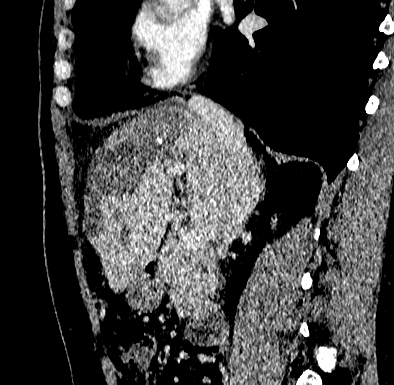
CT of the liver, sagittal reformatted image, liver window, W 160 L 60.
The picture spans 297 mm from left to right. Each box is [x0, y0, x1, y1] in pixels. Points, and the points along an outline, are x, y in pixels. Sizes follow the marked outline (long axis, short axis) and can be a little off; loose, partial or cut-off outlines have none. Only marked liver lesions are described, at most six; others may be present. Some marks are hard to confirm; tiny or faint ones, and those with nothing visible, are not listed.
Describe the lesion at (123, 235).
Hypoattenuating lesion in the liver, about 15 by 11 mm. It measures about 45 HU against about 80 HU in the liver around it.
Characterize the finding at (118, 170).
Hypoattenuating lesion in the liver, abutting the liver capsule, about 117 by 42 mm overall. Its attenuation is about 45 HU; the adjacent liver is about 75 HU. Its outline is notched, as when neighboring lesions touch.